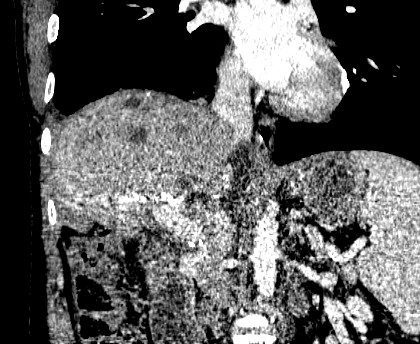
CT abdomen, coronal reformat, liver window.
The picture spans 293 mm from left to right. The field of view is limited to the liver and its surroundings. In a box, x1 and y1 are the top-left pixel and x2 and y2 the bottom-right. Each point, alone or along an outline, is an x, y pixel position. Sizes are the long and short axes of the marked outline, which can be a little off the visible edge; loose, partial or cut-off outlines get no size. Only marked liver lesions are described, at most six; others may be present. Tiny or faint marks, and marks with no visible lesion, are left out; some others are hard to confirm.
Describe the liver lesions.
This plane shows at least five marked liver lesions. (1) Round hypoattenuating lesion, in the right lobe, at (137, 134). Only its margin lies in this plane. (2) Hypoattenuating focal lesion in the right hepatic lobe, at (188, 183). (3) 8 x 6 mm hypoattenuating lesion in the right hepatic lobe, within x1=126 y1=98 x2=137 y2=105. (4) Hypoattenuating lesion in the right hepatic lobe, at (181, 129). Only its margin lies in this plane. (5) Hypoattenuating lesion in the right hepatic lobe, at (97, 134). At this size, lesion 3 is too small to characterize.
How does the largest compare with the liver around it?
Lesion 1 is hypoattenuating to the liver parenchyma by about 55 HU (30 versus 85 HU). Its margin is well defined.